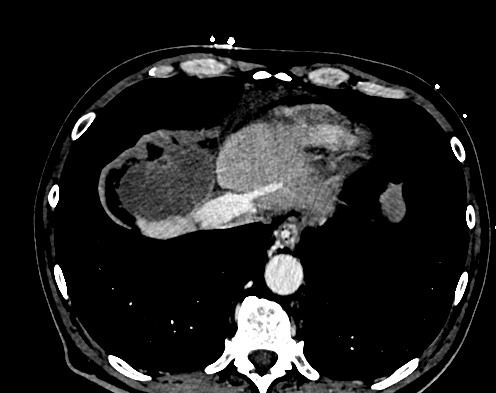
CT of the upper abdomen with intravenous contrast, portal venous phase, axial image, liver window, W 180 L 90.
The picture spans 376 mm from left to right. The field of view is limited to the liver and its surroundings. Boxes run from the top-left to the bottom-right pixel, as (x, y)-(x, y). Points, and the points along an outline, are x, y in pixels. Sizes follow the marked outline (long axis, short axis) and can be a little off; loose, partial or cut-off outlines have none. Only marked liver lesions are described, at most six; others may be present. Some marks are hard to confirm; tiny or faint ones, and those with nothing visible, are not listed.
This slice shows a large hypoattenuating, poorly enhancing lesion in the liver. It is hypoattenuating to the liver parenchyma by about 50 HU (50 versus 100 HU). Location on the image: (174, 188).